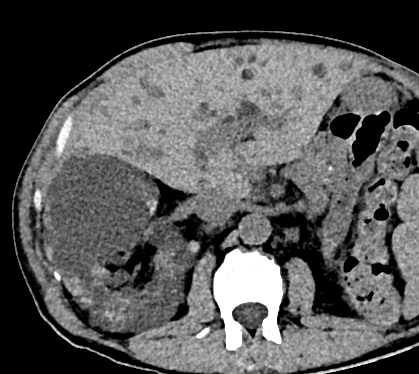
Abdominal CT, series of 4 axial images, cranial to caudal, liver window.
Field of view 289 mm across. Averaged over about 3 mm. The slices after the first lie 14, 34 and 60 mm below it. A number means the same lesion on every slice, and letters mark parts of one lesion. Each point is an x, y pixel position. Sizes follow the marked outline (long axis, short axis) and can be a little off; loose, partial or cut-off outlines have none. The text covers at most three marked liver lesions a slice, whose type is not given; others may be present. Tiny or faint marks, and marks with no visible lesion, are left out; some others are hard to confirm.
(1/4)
This slice shows at least five marked liver lesions. (1) Hypoattenuating lesion, mainly in the left lobe, at (239, 127). (2) Round hypoattenuating lesion, 1.1 x 1.0 cm, in the left hepatic lobe, at (319, 70). (3) 0.9 cm hypoattenuating lesion in the left liver lobe, at (247, 74). At this size, lesion 3 is too small to characterize.
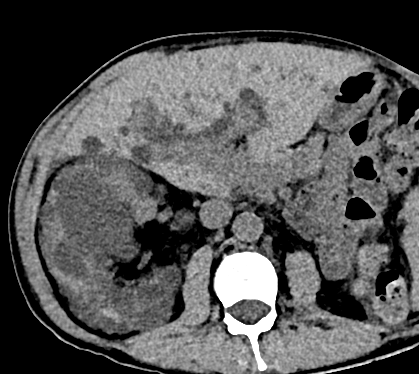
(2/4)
Two focal liver lesions are marked on this slice. (1) Large hypoattenuating lesion in the liver, at (158, 137). (4) Round hypoattenuating focal lesion, 1.5 x 1.3 cm, in the right liver lobe, at (91, 145).
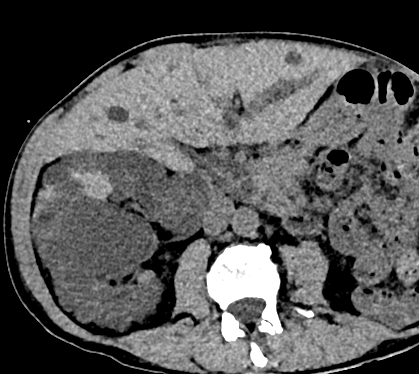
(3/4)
At least two marked liver lesions are seen on this slice. (5) Oval hypoattenuating lesion, 1.5 x 1.1 cm, in the right hepatic lobe, at (117, 114). (6) 1.2 x 1.0 cm hypoattenuating lesion in the left liver lobe, at (294, 58). Lesion 5 is hypoattenuating to the liver parenchyma by about 50 HU (10 versus 60 HU).
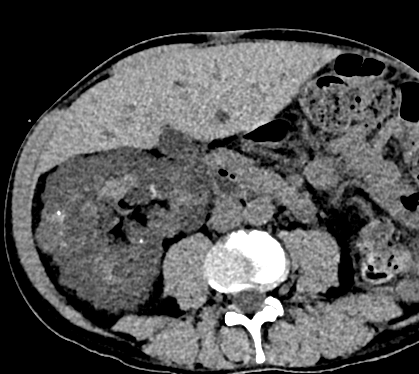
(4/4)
(7) A hypoattenuating focal lesion is seen in the left liver lobe; it measures about 1.0 x 0.9 cm on this slice. It is hypoattenuating to the liver parenchyma by about 40 HU (15 versus 55 HU). Position: (221, 116).
Conclusion: More than 15 liver lesions are marked in the scan in both lobes.